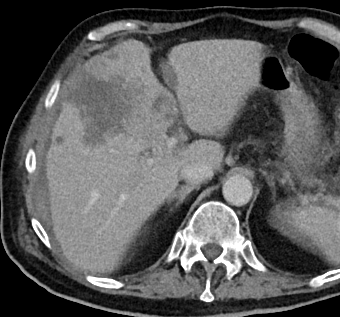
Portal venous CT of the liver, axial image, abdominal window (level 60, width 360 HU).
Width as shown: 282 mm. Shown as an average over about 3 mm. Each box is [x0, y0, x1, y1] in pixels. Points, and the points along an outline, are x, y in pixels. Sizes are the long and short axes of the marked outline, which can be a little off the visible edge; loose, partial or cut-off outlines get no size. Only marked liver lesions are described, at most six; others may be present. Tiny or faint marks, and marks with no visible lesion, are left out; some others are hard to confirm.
- Findings: Two marked liver lesions are seen on this slice. (1) Large poorly enhancing, hypoattenuating mass lesion, mainly in the right lobe, at (109, 105). (2) Hypoattenuating lesion, 8 mm, in the right liver lobe, within [55, 136, 63, 143]. Lesion 2 is too small to characterize.
- Appearance: Lesion 1 measures about 45 HU against about 90 HU in the liver around it. Its outline is notched, as when neighboring lesions touch.
- Impression: Two liver lesions in the right lobe on this slice.